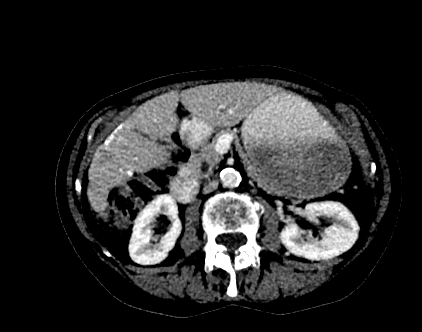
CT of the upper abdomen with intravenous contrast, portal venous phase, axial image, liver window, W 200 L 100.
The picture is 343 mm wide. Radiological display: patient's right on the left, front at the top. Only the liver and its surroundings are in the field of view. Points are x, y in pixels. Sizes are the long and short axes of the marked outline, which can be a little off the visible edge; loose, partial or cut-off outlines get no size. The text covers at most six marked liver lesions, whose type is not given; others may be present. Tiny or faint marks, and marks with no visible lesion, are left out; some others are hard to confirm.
Hypoattenuating lesion in the right lobe. This slice passes near its lower end. Position: (106, 156).